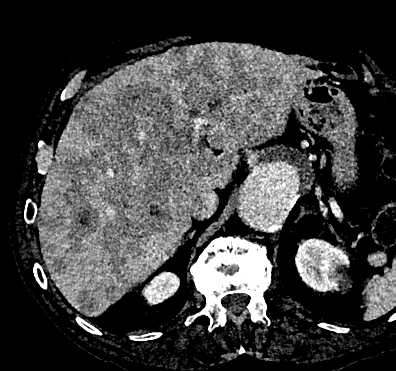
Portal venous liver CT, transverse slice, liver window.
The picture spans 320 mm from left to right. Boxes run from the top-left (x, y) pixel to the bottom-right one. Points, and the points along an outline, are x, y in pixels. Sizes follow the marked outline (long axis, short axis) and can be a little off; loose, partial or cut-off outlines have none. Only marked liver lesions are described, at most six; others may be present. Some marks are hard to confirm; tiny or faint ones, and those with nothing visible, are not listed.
FINDINGS: This slice shows four marked areas that join into one lesion outside it. (1a) Large hypoattenuating part, in the liver, at (147, 104). (1b) Lobulated mildly hypoattenuating part in the left lobe, at (250, 133). (1c) Faintly hypoattenuating part, in the liver, at (202, 166). (1d) Hypoattenuating part, 14 by 12 mm, in the right lobe, posteriorly, outline 54,259 63,259 67,261 68,267 63,272 55,271 51,265. Part 1a's attenuation is about 70 HU; the adjacent liver is about 90 HU. It could be a cluster of lesions or two adjacent lesions that have merged.